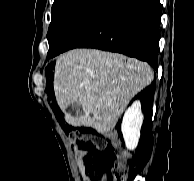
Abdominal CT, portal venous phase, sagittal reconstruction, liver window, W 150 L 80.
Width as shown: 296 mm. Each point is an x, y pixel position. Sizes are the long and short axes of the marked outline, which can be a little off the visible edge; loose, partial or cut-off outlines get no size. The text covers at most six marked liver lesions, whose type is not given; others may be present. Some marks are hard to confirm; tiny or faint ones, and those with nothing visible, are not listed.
At least two marked liver lesions are seen on this plane. (1) Hypoattenuating, poorly enhancing mass, 30 by 23 mm, in the right lobe, at (74, 109). (2) Hypoattenuating focal lesion in the right hepatic lobe, at (91, 114). This plane passes near its edge. Lesion 1's attenuation is about 60 HU; the adjacent liver is about 95 HU.